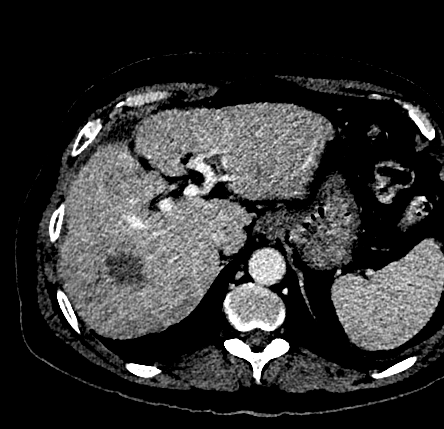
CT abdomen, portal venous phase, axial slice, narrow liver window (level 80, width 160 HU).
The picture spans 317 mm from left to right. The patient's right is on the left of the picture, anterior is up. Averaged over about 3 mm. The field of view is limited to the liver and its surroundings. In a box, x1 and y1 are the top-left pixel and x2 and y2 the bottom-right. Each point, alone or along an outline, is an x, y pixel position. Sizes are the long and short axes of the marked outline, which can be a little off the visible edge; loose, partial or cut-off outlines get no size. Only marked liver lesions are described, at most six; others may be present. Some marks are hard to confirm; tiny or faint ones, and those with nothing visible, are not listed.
Description: There is an ovoid poorly enhancing, hypoattenuating lesion in the right lobe. It is larger on the slices below. It is hypoattenuating to the liver parenchyma by about 35 HU (45 versus 80 HU). Location on the image: (124, 268).
Summary: Ovoid poorly enhancing, hypoattenuating lesion in the right lobe.